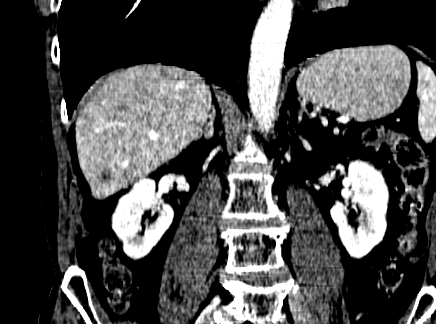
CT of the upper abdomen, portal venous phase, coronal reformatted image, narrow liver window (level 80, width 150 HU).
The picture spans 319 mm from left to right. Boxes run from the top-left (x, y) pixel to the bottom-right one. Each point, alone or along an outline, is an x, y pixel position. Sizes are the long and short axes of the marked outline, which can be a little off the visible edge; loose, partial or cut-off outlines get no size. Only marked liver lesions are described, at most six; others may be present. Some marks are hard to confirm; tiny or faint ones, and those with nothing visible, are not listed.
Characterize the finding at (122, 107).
Hypoattenuating lesion in the right hepatic lobe, about 7 x 5 mm. It is too small to characterize.
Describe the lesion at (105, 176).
Hypoattenuating, poorly enhancing lesion in the right liver lobe, about 12 x 10 mm. Its attenuation is about 55 HU; the adjacent liver is about 105 HU.
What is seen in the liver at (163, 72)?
Hypoattenuating focal lesion in the right liver lobe, about 5 mm. At this size it is too small to characterize.